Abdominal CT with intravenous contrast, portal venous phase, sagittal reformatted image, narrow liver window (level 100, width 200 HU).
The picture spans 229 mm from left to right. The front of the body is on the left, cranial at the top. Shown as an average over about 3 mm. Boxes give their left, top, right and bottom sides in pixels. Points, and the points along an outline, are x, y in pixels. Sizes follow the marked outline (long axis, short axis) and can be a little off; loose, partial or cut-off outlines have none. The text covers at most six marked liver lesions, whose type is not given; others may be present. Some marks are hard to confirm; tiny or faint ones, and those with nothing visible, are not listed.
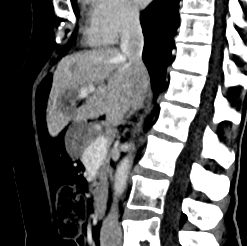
Ovoid hypoattenuating lesion in the left liver lobe, about 2.8 x 1.8 cm. It measures about 75 HU against about 110 HU in the liver around it. Location on the image: left=57, top=87, right=77, bottom=116.